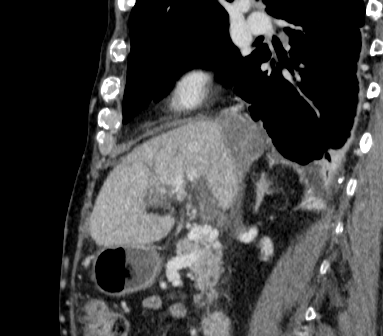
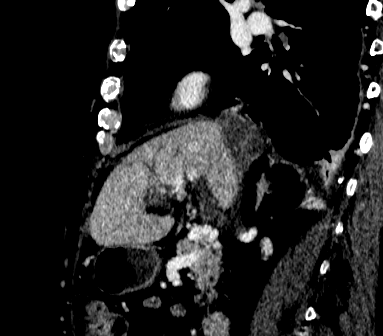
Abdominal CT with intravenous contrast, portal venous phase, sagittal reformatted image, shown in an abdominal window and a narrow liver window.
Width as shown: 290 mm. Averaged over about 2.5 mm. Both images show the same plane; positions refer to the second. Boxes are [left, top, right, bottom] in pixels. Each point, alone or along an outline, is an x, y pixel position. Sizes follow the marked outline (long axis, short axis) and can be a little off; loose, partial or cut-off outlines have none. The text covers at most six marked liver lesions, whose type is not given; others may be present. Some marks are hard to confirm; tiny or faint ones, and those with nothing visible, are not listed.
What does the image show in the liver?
Hypoattenuating, poorly enhancing mass lesion in the liver.
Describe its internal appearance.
Its attenuation is about 50 HU; the adjacent liver is about 100 HU.
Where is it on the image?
Location on the image: (240, 137).